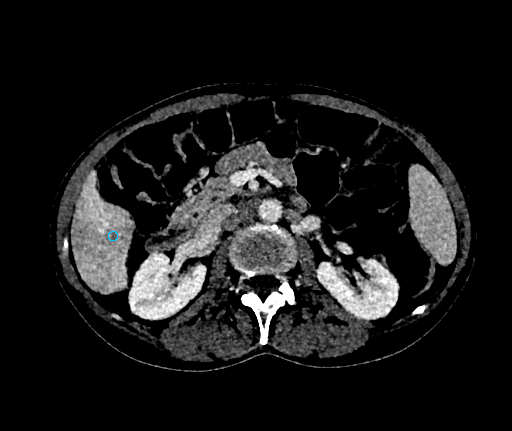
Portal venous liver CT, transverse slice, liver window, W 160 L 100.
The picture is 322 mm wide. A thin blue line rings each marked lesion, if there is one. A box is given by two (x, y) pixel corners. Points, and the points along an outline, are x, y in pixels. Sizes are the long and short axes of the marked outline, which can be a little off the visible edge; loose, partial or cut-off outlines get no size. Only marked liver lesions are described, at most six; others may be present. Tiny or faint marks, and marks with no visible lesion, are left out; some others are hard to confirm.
Description: This slice shows a hypoattenuating focal lesion in the right lobe, about 5 mm. At this size it is too small to characterize.
Summary: Hypoattenuating focal lesion in the right lobe, 5 mm on this slice.